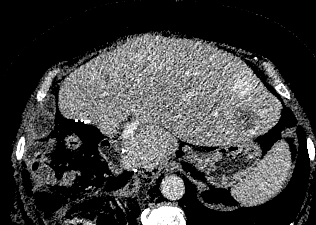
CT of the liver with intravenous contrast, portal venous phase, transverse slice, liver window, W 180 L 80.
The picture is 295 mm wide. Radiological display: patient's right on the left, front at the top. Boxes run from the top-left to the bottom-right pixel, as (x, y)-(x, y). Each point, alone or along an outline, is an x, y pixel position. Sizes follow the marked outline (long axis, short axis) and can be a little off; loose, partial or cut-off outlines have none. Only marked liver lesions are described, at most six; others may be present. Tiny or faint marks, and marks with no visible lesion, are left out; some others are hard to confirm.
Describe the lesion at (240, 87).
Hyperattenuating lesion in the liver. Its attenuation is about 120 HU; the adjacent liver is about 100 HU.
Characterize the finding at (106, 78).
Hypoattenuating lesion in the liver, about 6 mm. At this size it is too small to characterize.
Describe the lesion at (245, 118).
Hypoattenuating lesion in the liver, about 23 x 21 mm. Its attenuation is about 65 HU; the adjacent liver is about 95 HU.